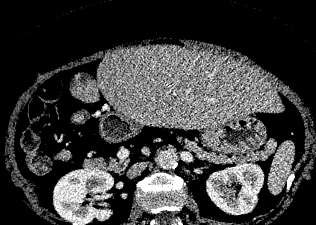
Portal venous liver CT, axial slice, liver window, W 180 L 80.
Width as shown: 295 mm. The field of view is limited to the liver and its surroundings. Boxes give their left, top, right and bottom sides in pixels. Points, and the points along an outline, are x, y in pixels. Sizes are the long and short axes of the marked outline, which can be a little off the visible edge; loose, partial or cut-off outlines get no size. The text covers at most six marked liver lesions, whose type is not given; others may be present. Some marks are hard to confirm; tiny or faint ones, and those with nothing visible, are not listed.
On this image: Hypoattenuating lesion in the liver, abutting the liver capsule. It lies at (83, 78).
Conclusion: Hypoattenuating lesion in the liver.